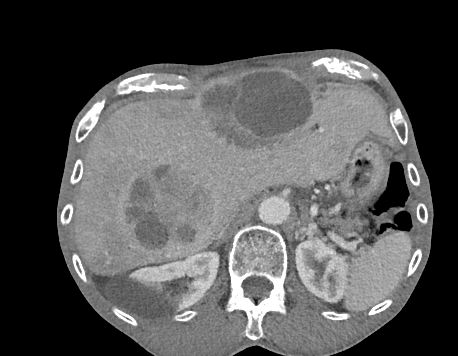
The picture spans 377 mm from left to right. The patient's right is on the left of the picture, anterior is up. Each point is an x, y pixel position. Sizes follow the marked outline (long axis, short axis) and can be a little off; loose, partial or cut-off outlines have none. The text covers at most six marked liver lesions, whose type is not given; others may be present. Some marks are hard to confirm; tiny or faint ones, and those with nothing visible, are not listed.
CT of the upper abdomen with intravenous contrast, portal venous phase, axial slice, soft-tissue window, W 360 L 60.
At least two marked liver lesions are seen on this slice. (1) Round hypoattenuating lesion, 8.2 x 7.4 cm, mostly in the right hepatic lobe, at (165, 212). (2) Oval hypoattenuating lesion, 9.0 x 6.5 cm, in the left liver lobe, at (256, 109). Lesion 1 is hypoattenuating to the liver parenchyma by about 20 HU (70 versus 90 HU). It is partially enhancing, ranging from about 30 to 100 HU.